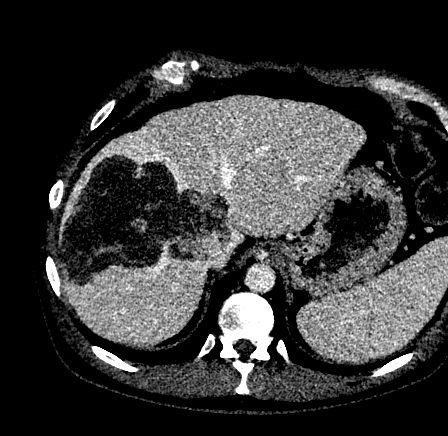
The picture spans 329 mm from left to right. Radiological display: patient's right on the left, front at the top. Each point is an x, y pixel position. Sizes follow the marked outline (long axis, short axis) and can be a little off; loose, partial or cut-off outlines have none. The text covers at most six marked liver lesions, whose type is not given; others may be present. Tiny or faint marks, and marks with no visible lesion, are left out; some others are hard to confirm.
CT abdomen with intravenous contrast, portal venous phase, axial slice, liver window.
- Findings: There is a lobulated hypoattenuating mass mainly in the right lobe, measuring about 133 x 84 mm overall.
- Appearance: It is hypoattenuating to the liver parenchyma by about 85 HU (35 versus 120 HU). It enhances only in part. Its outline is notched, as when neighboring lesions touch. Its margin is well defined.
- Impression: Lobulated hypoattenuating mass mainly in the right lobe, 13.3 cm on this slice.